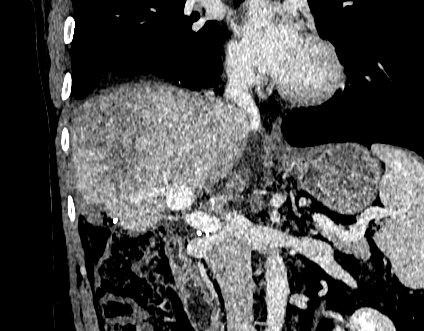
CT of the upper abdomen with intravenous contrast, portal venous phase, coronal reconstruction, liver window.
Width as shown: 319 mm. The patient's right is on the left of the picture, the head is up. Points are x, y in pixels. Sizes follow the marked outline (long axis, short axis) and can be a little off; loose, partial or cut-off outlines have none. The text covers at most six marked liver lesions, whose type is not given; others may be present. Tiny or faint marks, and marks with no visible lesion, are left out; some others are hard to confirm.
There is a lobulated lesion with heterogeneous enhancement in the right lobe. It may consist of adjoining lesions. It lies at (110, 169).